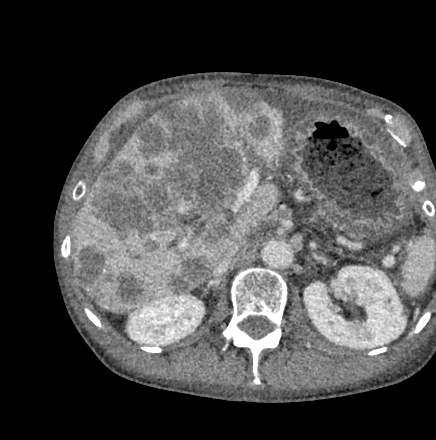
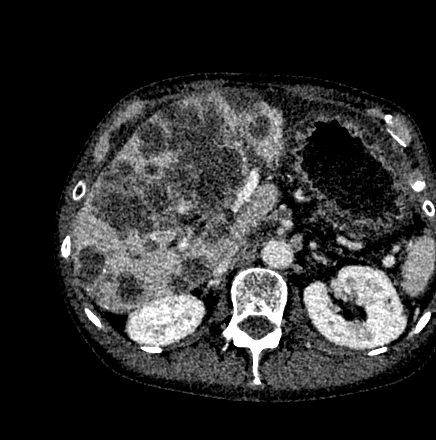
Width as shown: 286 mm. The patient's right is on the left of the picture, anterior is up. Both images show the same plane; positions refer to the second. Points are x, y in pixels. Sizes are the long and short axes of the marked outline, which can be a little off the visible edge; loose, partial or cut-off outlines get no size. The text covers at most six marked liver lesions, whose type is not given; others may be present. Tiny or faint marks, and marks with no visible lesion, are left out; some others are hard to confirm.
CT of the upper abdomen with intravenous contrast, portal venous phase, transverse slice, shown in an abdominal window and a narrow liver window.
On this image: There are six marked areas on this slice; they are parts of two liver lesions. (1a) Hypoattenuating part, 109 x 91 mm overall, in the liver, at (207, 177). (1b) Lobulated poorly enhancing, hypoattenuating part in the left hepatic lobe, 42 x 20 mm overall, at (240, 102). (1c) 31 x 20 mm ovoid poorly enhancing, hypoattenuating part mostly in the right hepatic lobe, at (195, 271). (2) 25 x 19 mm poorly enhancing, hypoattenuating lesion in the right hepatic lobe, at (90, 263). (1d) 21 x 19 mm round hypoattenuating, poorly enhancing part in the right hepatic lobe, posteriorly, at (130, 289). (1e) 8 mm hypoattenuating part in the right lobe, at (151, 245). Part 1a is hypoattenuating to the liver parenchyma by about 55 HU (55 versus 110 HU). It enhances only in part, measuring from about 30 to 100 HU. It may consist of adjoining lesions.
Summary: Multiple liver lesions in both lobes, up to 10.9 cm here. All are hypoattenuating to the liver.